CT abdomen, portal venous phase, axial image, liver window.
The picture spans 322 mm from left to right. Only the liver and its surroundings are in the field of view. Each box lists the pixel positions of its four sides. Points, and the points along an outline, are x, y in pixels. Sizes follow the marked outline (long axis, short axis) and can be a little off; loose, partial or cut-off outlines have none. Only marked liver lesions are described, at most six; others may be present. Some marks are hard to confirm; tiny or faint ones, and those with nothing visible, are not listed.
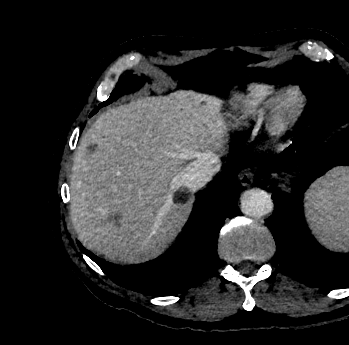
Three focal liver lesions are marked on this slice. (1) 18 by 15 mm round hypoattenuating lesion in the right hepatic lobe, outline (181, 187) (185, 187) (188, 189) (190, 193) (190, 197) (185, 203) (177, 203) (173, 200) (174, 192). (2) Rounded hypoattenuating focal lesion, 14 by 13 mm, in the right hepatic lobe, outline (114, 212) (118, 212) (121, 215) (119, 225) (113, 225) (107, 221) (108, 215). (3) Hypoattenuating focal lesion, in the right hepatic lobe, at (91, 148). This slice passes near its upper end. Lesion 1's attenuation is about 30 HU; the adjacent liver is about 115 HU.